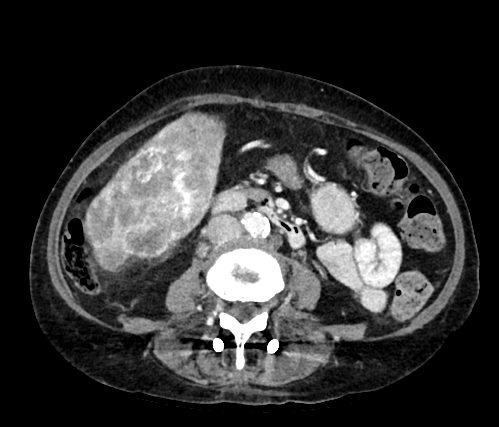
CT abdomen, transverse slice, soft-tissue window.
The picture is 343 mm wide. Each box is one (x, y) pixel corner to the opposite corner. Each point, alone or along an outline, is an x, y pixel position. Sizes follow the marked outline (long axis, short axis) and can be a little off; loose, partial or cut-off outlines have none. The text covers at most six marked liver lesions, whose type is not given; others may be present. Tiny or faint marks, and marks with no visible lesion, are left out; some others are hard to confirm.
There is a large lesion mainly in the right lobe, subcapsular. It is heterogeneous, ranging from about 70 to 180 HU. It lies at (153, 199).